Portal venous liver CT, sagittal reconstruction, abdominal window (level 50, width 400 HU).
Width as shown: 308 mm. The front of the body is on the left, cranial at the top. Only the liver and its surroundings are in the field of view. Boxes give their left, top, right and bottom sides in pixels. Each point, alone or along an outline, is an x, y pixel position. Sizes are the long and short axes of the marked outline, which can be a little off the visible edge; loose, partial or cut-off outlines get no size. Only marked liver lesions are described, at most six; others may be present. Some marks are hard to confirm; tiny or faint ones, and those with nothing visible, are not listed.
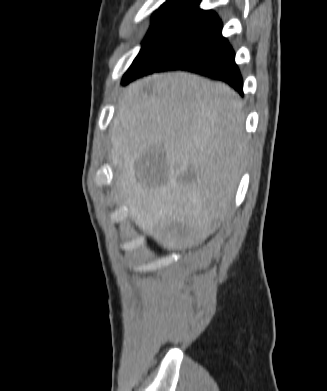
On this image: At least three marked liver lesions are seen on this plane. (1) Large lesion in the right liver lobe, at (155, 126). (2) 37 x 24 mm ovoid hypoattenuating mass in the right hepatic lobe, within left=155, top=219, right=192, bottom=245. (3) Hypoattenuating, poorly enhancing focal lesion, 20 x 16 mm, in the right hepatic lobe, within left=178, top=166, right=195, bottom=184.
IMPRESSION: Multiple liver lesions in the right lobe.